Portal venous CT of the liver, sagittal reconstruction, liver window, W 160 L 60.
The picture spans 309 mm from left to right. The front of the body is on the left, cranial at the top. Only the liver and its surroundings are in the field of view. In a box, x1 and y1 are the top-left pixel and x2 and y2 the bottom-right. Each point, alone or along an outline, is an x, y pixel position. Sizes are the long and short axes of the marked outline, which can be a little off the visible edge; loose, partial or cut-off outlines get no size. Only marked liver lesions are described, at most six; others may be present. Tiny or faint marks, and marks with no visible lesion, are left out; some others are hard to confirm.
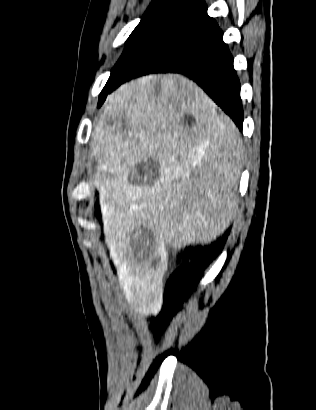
Findings: This plane shows at least two marked liver lesions. (1) Large lobulated lesion with heterogeneous contrast enhancement in the right hepatic lobe, subcapsular, at (158, 126). (2) Hypoattenuating, poorly enhancing mass, 4.8 x 3.3 cm, in the right lobe, within x1=126 y1=223 x2=160 y2=271. Lesion 1 may consist of adjoining lesions.
Conclusion: Multiple liver lesions in the right lobe.